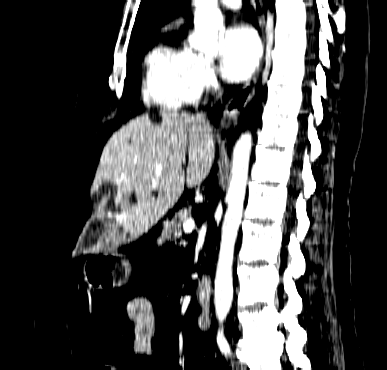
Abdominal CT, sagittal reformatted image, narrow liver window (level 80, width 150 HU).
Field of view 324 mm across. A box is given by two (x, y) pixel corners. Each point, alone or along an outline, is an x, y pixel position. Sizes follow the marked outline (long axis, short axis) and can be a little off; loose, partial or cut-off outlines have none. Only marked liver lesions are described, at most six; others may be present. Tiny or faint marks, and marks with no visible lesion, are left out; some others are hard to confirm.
Findings: This plane shows four marked areas, which belong to three liver lesions. (1a) Large lobulated hypoattenuating part in the left liver lobe, at (104, 231). (2) 16 x 10 mm ovoid hypoattenuating lesion in the left hepatic lobe, within (149, 107)-(161, 124). (1b) 13 x 8 mm hypoattenuating part in the left liver lobe, within (127, 191)-(136, 205). (3) 6 x 4 mm hypoattenuating focal lesion in the left lobe, within (153, 191)-(157, 196). Part 1a measures about 65 HU against about 110 HU in the liver around it. Its attenuation is heterogeneous, from about 25 to 100 HU. It may consist of adjoining lesions.
Summary: Multiple liver lesions in the left lobe. All are hypoattenuating to the liver.